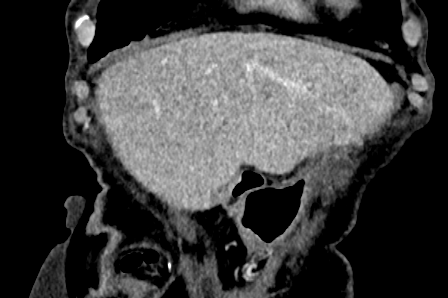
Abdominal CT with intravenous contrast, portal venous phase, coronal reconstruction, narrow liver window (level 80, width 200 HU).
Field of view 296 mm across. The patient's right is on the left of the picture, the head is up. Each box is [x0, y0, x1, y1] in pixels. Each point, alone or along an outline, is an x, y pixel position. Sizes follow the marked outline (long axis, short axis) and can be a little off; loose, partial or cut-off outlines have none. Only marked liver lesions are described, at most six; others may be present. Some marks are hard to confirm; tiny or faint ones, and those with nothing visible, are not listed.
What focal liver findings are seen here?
A hypoattenuating lesion is seen in the left liver lobe.
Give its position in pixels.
Location on the image: (220, 189).